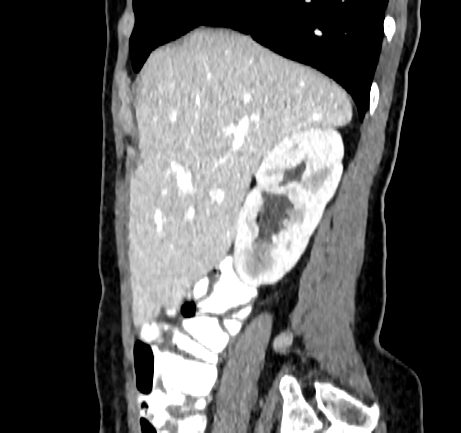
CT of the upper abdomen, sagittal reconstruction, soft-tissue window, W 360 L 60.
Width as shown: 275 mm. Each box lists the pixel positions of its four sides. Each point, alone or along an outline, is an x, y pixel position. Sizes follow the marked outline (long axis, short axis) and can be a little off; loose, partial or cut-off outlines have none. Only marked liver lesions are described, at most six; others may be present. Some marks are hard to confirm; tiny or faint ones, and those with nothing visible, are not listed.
FINDINGS: No liver lesion is outlined on this plane. The liver measures about 155 HU.